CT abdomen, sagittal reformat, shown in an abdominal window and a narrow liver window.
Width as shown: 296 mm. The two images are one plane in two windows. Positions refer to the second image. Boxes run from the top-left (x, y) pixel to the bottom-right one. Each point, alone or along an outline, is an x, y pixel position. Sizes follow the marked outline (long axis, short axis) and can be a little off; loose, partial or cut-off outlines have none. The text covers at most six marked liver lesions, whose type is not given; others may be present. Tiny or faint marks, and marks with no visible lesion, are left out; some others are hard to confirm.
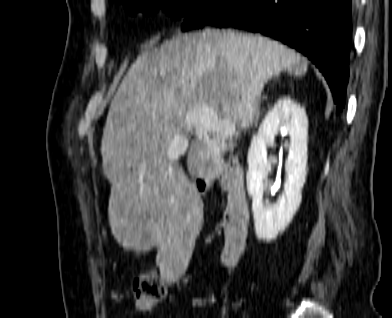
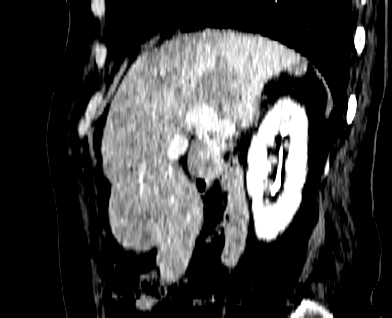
{"findings": "This plane shows at least three marked liver lesions. (1) Lesion, 45 x 41 mm overall, mostly in the right hepatic lobe, within (192, 56) to (245, 114). (2) Faintly hypoattenuating lesion in the liver, at (178, 51). (3) Lesion, in the right liver lobe, subcapsular, at (209, 164).", "appearance": "Lesion 1 could be a cluster of lesions or two adjacent lesions that have merged.", "impression": "Multiple liver lesions."}